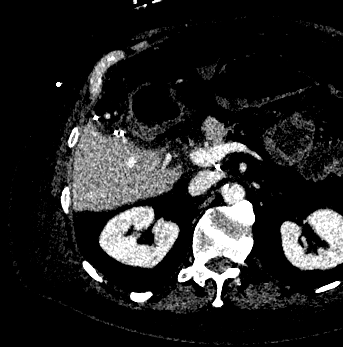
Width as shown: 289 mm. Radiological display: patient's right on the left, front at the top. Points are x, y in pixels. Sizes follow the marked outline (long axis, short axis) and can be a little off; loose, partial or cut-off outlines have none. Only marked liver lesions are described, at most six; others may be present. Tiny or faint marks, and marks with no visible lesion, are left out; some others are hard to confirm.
Portal venous abdominal CT, axial slice, narrow liver window (level 90, width 150 HU).
No focal liver lesion is marked on this slice. The liver measures about 100 HU.